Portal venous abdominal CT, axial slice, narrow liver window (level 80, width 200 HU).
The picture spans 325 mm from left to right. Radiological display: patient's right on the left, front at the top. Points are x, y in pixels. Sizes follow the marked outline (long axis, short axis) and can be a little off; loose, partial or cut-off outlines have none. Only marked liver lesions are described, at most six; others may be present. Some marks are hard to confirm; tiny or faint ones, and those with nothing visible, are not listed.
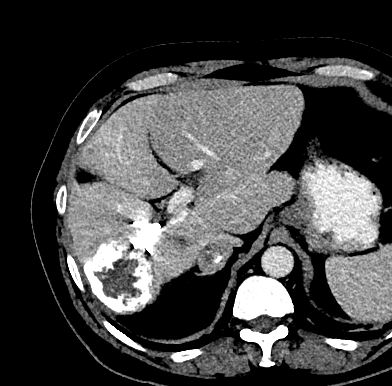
A large heterogeneous mass lesion is seen in the right lobe, abutting the liver capsule. It may consist of adjoining lesions. A markedly hyperattenuating focus of over 1000 HU lies within it. It lies at (117, 275).